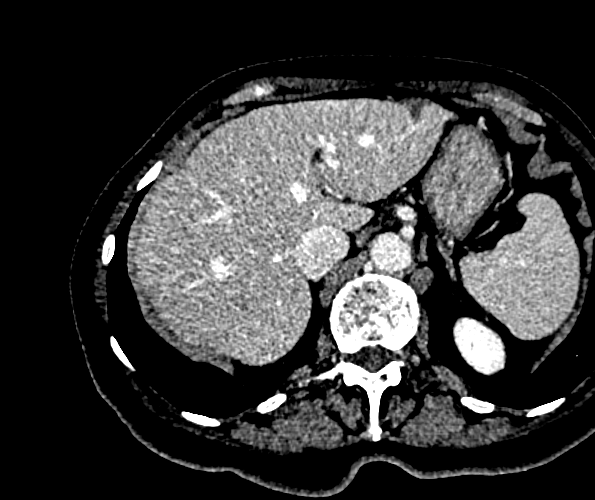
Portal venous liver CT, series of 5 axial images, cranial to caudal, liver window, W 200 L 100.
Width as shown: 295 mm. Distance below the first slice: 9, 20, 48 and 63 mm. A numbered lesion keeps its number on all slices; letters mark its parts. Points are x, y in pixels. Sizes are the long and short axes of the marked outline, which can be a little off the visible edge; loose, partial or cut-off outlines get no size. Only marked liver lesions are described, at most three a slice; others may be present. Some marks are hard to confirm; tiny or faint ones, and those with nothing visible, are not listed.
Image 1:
(1) This slice shows a hypoattenuating, poorly enhancing lesion in the left hepatic lobe, subcapsular, about 11 by 9 mm. It is hypoattenuating to the liver parenchyma by about 80 HU (50 versus 130 HU). It is well defined. Position: (415, 105).
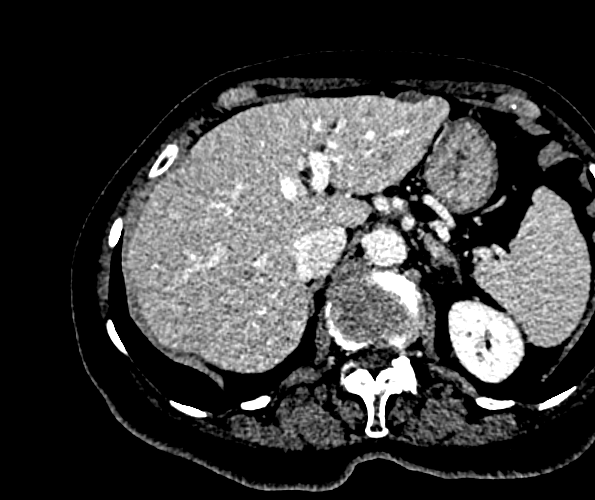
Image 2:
(1) This slice shows a hypoattenuating focal lesion in the left hepatic lobe, subcapsular. Location on the image: (410, 97).
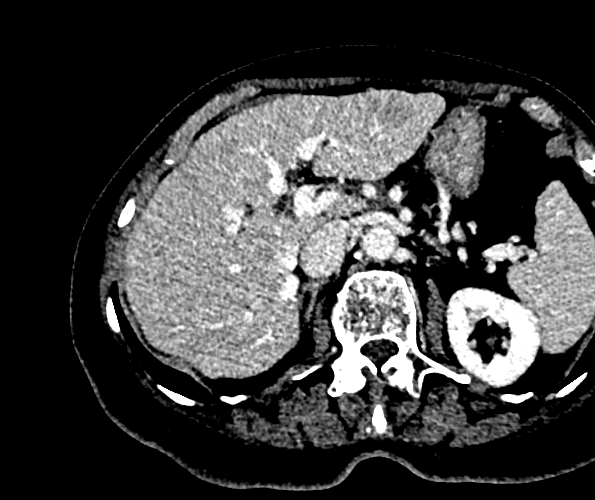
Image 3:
(2) Round hypoattenuating focal lesion in the left liver lobe, about 16 by 15 mm. It is hypoattenuating to the liver parenchyma by about 20 HU (110 versus 130 HU). Position: (395, 110).
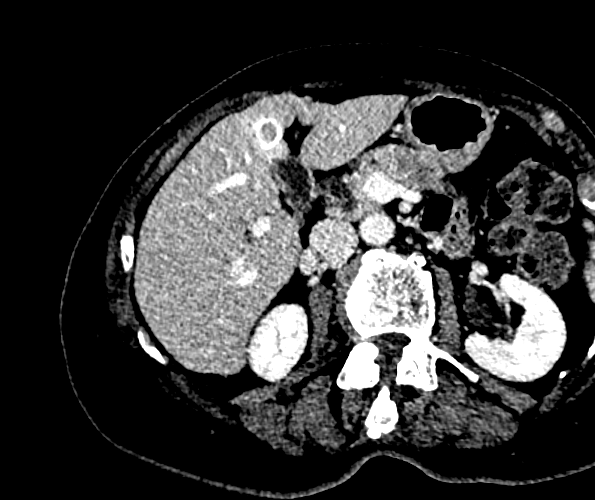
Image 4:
(3) A focal lesion is seen in the liver. Position: (266, 133).
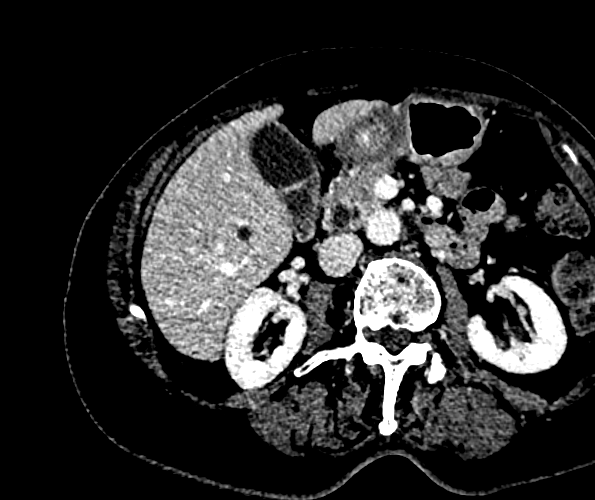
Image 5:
(4) A hypoattenuating lesion is seen in the right hepatic lobe; it measures about 6 mm on this slice. At this size it is too small to characterize. Location on the image: (244, 233).
Conclusion: These slices show four marked liver lesions in both lobes. The largest has a longest axial diameter of 18 mm over all slices, spans 17 mm from top to bottom and holds about 2.1 mL.